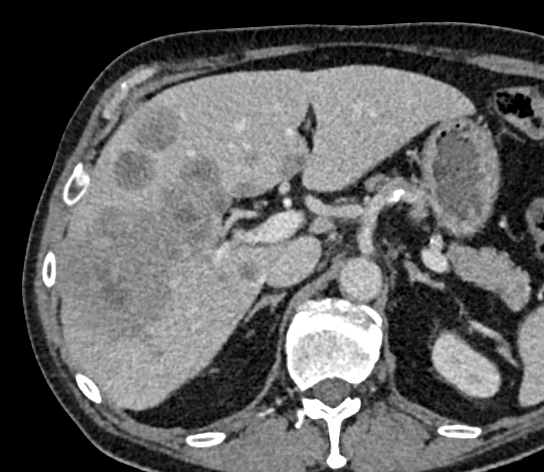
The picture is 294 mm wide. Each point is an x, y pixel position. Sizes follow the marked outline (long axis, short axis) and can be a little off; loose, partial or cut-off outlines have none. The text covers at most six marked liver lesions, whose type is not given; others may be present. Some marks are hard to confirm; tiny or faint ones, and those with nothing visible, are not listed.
CT of the upper abdomen, portal venous phase, axial image, soft-tissue window, W 350 L 50.
FINDINGS: This slice shows six marked areas, which belong to five liver lesions. (1a) Lobulated hypoattenuating part, 119 x 68 mm overall, in the right hepatic lobe, at (118, 273). (1b) Poorly enhancing, hypoattenuating part mainly in the right lobe, 50 x 22 mm overall, at (157, 129). (2) 13 x 10 mm ovoid hypoattenuating focal lesion in the left hepatic lobe, at (290, 164). (3) 11 x 10 mm hypoattenuating, poorly enhancing lesion in the right liver lobe, at (248, 271). (4) Hypoattenuating lesion in the liver, at (252, 158). This slice passes near its lower end. (5) Hypoattenuating lesion, 6 mm, in the right hepatic lobe, toward the back, at (157, 353). Part 1a measures about 65 HU against about 100 HU in the liver around it. It may consist of adjoining lesions.
Impression: Multiple liver lesions in both lobes, up to 11.9 cm here. All are hypoattenuating to the liver.